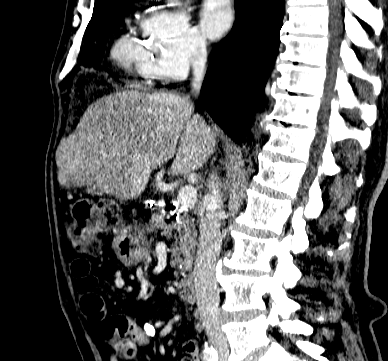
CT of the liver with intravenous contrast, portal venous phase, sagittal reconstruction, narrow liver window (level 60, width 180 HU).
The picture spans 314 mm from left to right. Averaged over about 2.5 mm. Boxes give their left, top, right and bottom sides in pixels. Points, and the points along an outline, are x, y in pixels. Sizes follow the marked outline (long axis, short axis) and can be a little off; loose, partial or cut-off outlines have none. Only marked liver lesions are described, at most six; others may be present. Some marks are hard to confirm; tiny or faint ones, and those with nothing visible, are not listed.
{"findings": "A large lesion is seen in the left hepatic lobe, abutting the liver capsule.", "position": "(101, 131).", "impression": "Large lesion in the left hepatic lobe on this plane."}